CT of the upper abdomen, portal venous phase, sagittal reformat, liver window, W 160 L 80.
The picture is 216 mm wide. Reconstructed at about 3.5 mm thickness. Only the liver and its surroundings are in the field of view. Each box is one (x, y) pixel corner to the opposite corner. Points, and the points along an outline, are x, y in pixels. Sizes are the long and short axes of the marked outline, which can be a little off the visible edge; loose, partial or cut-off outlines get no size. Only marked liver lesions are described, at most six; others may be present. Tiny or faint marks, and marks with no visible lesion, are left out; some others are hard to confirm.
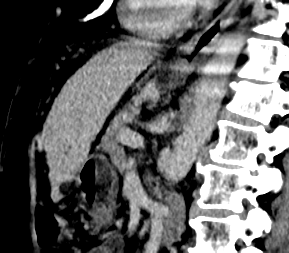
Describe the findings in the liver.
This plane shows an oval hypoattenuating focal lesion in the left hepatic lobe, about 1.2 x 0.8 cm.
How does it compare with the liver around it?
It is hypoattenuating to the liver parenchyma by about 75 HU (15 versus 90 HU).
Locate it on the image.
Its outline runs through 63,180 68,180 69,184 68,192 64,194 59,192 60,184.